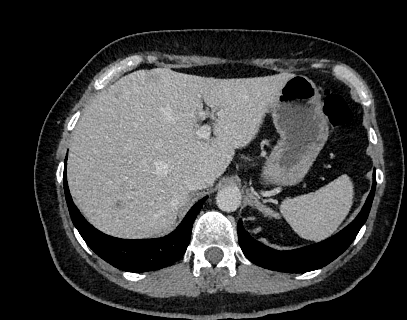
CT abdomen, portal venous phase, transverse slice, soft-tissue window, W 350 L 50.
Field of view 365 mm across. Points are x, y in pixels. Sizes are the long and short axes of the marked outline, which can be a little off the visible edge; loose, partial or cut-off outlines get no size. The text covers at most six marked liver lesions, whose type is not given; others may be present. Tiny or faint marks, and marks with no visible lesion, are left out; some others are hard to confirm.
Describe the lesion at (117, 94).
Hypoattenuating lesion in the liver, about 4 mm. It is too small to characterize.
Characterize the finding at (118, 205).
Hypoattenuating lesion in the right lobe, posteriorly, about 9 mm. It is too small to characterize.
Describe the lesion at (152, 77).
Hypoattenuating lesion in the liver, about 12 by 9 mm. It measures about 75 HU against about 105 HU in the liver around it.